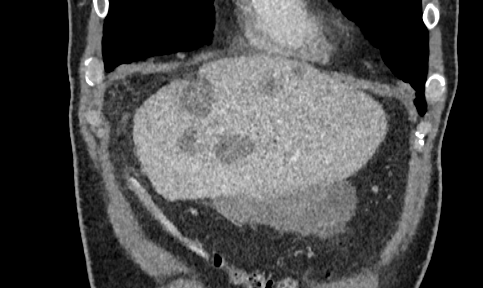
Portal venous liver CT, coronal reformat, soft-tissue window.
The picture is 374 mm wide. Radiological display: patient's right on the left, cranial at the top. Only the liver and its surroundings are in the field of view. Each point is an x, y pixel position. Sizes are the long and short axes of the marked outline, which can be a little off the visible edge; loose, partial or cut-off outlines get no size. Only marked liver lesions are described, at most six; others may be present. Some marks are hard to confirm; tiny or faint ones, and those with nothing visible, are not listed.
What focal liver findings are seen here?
This plane shows five marked areas, which belong to three liver lesions. (1a) Poorly enhancing, hypoattenuating part, 3.1 x 2.4 cm, in the left hepatic lobe, at (231, 147). (1b) Hypoattenuating part, 2.8 x 2.4 cm, in the liver, at (196, 97). (1c) Hypoattenuating, poorly enhancing part in the liver, at (188, 143). (2) Hypoattenuating, poorly enhancing lesion in the left lobe, at (269, 85). (3) 1.2 x 1.0 cm rounded poorly enhancing, hypoattenuating lesion in the left liver lobe, at (299, 72).
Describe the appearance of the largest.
Part 1a is hypoattenuating to the liver parenchyma by about 60 HU (45 versus 105 HU). It is well circumscribed.